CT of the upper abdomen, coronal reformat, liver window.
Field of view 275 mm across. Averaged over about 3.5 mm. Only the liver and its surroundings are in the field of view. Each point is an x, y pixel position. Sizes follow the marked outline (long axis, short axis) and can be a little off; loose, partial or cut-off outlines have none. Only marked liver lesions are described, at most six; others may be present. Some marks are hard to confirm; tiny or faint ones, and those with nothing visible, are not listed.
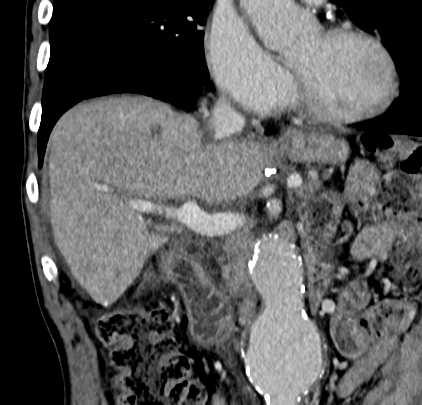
This plane shows a hypoattenuating lesion in the liver, about 10 by 9 mm. It is hypoattenuating to the liver parenchyma by about 35 HU (50 versus 85 HU). Position: (156, 131).